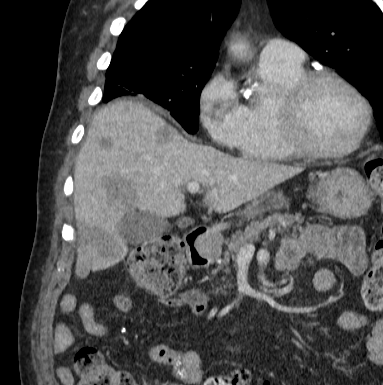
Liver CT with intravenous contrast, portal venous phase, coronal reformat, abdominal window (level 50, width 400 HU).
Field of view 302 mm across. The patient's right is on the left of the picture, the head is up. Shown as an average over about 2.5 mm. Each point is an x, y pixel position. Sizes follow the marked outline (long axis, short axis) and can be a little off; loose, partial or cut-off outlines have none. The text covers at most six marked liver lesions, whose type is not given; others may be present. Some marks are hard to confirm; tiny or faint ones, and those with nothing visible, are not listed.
Description: At least four marked liver lesions are seen on this plane. (1) Hypoattenuating, poorly enhancing lesion in the right lobe, at (95, 244). (2) Hypoattenuating, poorly enhancing lesion, 35 x 29 mm, in the right hepatic lobe, at (120, 191). (3) Hypoattenuating, poorly enhancing lesion in the liver, at (165, 134). Only its margin lies in this plane. (4) Hypoattenuating, poorly enhancing focal lesion, 11 x 11 mm, in the right hepatic lobe, at (106, 143). Lesion 1 is hypoattenuating to the liver parenchyma by about 35 HU (60 versus 95 HU).
Impression: Multiple liver lesions. All are hypoattenuating to the liver.